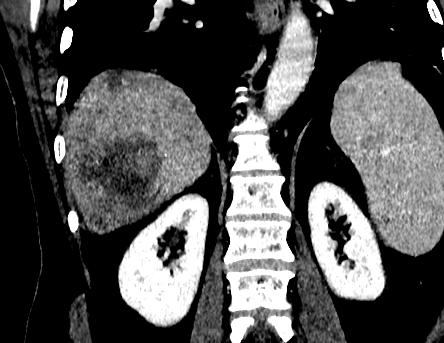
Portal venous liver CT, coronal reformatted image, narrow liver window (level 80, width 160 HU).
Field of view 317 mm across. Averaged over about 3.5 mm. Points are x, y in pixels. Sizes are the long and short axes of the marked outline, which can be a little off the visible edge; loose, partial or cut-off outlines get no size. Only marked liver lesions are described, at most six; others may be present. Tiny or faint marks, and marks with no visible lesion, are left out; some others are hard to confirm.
FINDINGS: This plane shows two marked liver lesions. (1) Large hypoattenuating, poorly enhancing mass lesion in the right hepatic lobe, at (128, 166). (2) Rounded poorly enhancing, hypoattenuating focal lesion in the right liver lobe, subcapsular, at (113, 79). This plane passes near its edge. Lesion 1 measures about 40 HU against about 75 HU in the liver around it. It may consist of adjoining lesions.
Conclusion: Two liver lesions in the right lobe on this plane.